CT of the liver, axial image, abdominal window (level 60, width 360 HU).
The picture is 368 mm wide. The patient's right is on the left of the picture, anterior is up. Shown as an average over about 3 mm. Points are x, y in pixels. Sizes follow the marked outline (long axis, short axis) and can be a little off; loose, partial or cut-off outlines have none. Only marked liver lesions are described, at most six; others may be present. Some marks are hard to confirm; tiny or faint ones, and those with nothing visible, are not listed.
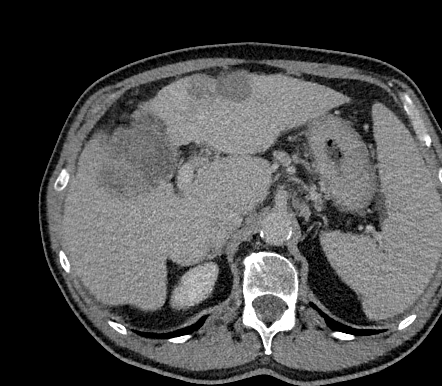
On this image: One marked liver lesion appears as two separate parts on this slice. (1a) 7.6 x 5.9 cm hypoattenuating part mostly in the right hepatic lobe, at (143, 157). (1b) 5.4 x 2.5 cm hypoattenuating part mainly in the left lobe, subcapsular, at (234, 86). Part 1a is hypoattenuating to the liver parenchyma by about 40 HU (40 versus 80 HU).